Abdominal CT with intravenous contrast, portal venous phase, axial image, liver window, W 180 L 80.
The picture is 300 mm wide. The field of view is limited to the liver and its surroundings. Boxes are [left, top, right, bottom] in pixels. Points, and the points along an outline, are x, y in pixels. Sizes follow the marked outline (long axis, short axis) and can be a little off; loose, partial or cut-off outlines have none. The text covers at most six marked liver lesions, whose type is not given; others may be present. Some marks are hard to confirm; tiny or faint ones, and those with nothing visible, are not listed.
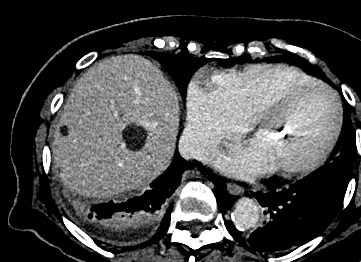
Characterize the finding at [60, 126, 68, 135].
Hypoattenuating lesion in the right liver lobe, about 9 x 7 mm. It is too small to characterize.
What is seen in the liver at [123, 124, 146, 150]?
Rounded hypoattenuating focal lesion in the liver, about 23 x 20 mm. Its attenuation is about 15 HU; the adjacent liver is about 90 HU. It is well defined.